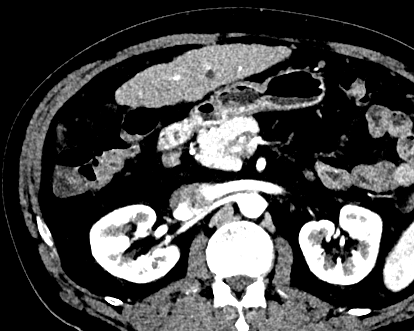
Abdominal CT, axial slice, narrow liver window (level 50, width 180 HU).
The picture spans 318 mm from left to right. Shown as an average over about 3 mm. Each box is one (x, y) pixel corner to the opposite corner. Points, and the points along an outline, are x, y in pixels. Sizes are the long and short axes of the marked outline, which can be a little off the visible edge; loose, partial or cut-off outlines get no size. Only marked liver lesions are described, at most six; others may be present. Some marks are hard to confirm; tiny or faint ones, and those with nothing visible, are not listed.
FINDINGS: There is a hypoattenuating lesion in the left lobe, measuring about 0.7 cm. It is too small to characterize. Outline: 209,70 211,70 214,74 214,76 210,79 206,76 206,73.
Summary: Hypoattenuating lesion, 7 mm, in the left lobe.